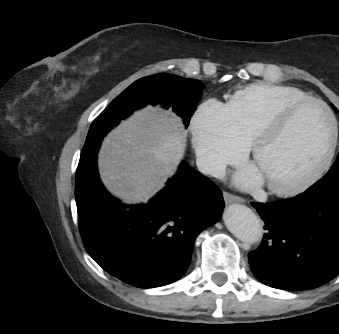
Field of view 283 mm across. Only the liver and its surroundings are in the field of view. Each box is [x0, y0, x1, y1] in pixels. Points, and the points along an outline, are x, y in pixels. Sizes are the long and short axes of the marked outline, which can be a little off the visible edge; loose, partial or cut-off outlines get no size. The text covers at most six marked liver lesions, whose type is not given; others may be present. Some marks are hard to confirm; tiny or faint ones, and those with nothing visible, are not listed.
Abdominal CT, axial image, soft-tissue window, W 400 L 40.
{"findings": "A hyperattenuating lesion is seen in the liver, subcapsular.", "appearance": "It measures about 90 HU against about 65 HU in the liver around it.", "position": "(171, 151).", "impression": "Hyperattenuating lesion in the liver."}